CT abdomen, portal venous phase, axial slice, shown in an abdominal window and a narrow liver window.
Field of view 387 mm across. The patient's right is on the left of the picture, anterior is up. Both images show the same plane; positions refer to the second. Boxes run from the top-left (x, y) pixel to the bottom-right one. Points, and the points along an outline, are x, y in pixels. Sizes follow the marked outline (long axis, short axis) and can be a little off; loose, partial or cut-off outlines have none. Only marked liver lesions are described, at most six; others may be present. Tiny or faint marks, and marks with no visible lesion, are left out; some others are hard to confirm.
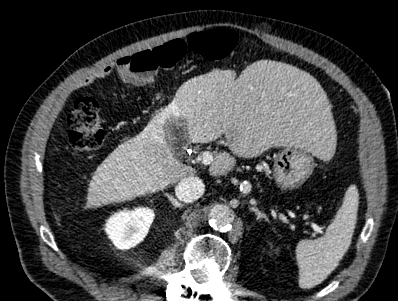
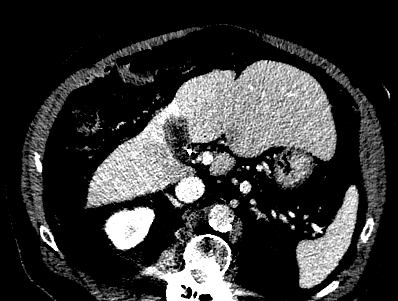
Findings: There is a hypoattenuating focal lesion in the left hepatic lobe. It measures about 70 HU against about 100 HU in the liver around it. Location on the image: (232, 133).
Conclusion: Hypoattenuating focal lesion in the left hepatic lobe on this slice.